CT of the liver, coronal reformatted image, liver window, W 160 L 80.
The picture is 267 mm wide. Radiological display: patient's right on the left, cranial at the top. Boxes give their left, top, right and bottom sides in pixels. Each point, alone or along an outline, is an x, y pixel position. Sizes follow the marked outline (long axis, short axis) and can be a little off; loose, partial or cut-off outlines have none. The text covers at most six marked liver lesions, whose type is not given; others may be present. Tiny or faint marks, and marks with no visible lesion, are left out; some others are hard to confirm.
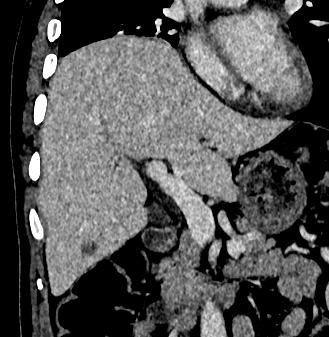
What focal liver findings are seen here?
This plane shows a hypoattenuating lesion in the right hepatic lobe, about 1.5 x 1.3 cm.
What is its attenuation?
Its attenuation is about 50 HU; the adjacent liver is about 90 HU.
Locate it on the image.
Location on the image: left=81, top=241, right=98, bottom=256.